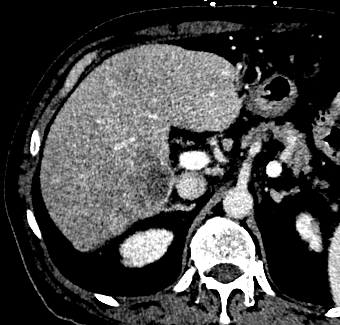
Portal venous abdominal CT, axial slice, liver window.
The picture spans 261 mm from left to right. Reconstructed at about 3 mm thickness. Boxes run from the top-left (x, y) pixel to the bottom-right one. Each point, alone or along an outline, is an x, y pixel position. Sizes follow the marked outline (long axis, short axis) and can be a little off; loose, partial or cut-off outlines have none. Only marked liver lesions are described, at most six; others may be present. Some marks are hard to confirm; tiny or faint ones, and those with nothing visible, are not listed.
There is a hypoattenuating mass mainly in the right lobe. This slice passes near its lower end. It is hypoattenuating to the liver parenchyma by about 25 HU (60 versus 85 HU). Location on the image: (151, 181).